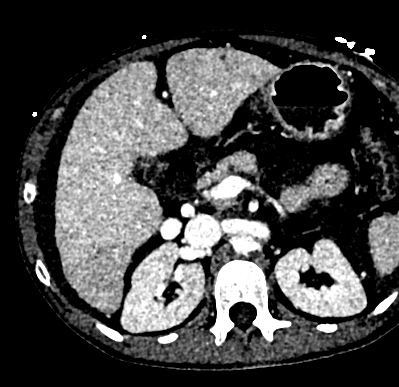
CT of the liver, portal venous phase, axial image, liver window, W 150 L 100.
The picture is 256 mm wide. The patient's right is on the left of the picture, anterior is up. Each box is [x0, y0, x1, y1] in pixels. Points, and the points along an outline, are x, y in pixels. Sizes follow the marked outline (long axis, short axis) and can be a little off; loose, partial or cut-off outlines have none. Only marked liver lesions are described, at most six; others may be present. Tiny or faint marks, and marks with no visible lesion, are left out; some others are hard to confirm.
There is a hypoattenuating lesion in the left liver lobe, measuring about 0.5 cm. It is too small to characterize. Location on the image: [220, 54, 226, 60].